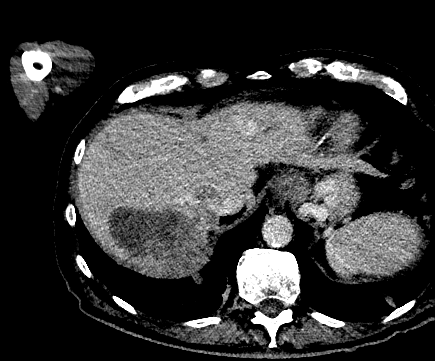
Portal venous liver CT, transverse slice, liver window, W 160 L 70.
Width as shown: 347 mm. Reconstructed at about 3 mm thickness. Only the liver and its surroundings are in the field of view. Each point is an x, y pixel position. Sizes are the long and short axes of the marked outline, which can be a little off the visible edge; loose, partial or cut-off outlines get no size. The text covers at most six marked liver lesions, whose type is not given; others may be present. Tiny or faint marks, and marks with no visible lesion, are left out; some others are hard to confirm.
One marked liver lesion appears as two separate parts on this slice. (1a) Oval poorly enhancing, hypoattenuating part, 8.4 x 4.6 cm, in the right hepatic lobe, at (168, 237). (1b) Hypoattenuating part, in the liver, at (210, 193). Part 1a measures about 40 HU against about 75 HU in the liver around it.